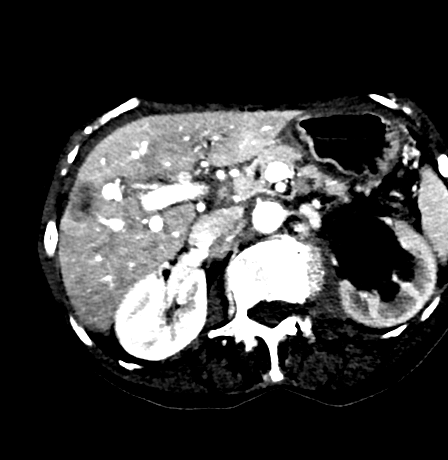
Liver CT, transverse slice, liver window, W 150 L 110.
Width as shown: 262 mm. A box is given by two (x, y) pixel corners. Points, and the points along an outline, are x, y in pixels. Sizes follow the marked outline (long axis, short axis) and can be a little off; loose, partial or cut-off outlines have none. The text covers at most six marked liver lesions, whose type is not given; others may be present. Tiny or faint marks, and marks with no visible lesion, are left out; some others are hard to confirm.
Description: An ovoid hypoattenuating lesion is seen in the right liver lobe; it measures about 23 by 17 mm on this slice. It is hypoattenuating to the liver parenchyma by about 45 HU (95 versus 140 HU). Its outline runs through (83, 183) (90, 184) (97, 190) (99, 204) (93, 215) (76, 220) (70, 215) (69, 207) (76, 188).
Conclusion: Ovoid hypoattenuating lesion in the right liver lobe, up to 2.3 cm here.